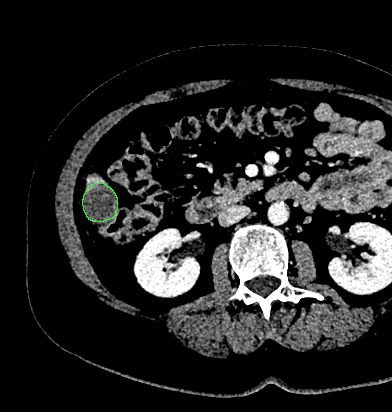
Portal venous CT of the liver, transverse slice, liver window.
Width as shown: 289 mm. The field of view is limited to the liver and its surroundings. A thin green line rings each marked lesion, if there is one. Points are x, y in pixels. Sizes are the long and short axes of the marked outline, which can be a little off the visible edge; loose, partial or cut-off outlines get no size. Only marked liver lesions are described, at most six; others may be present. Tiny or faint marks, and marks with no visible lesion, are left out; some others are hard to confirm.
A lesion is seen in the right lobe; it measures about 2.8 x 2.6 cm on this slice.